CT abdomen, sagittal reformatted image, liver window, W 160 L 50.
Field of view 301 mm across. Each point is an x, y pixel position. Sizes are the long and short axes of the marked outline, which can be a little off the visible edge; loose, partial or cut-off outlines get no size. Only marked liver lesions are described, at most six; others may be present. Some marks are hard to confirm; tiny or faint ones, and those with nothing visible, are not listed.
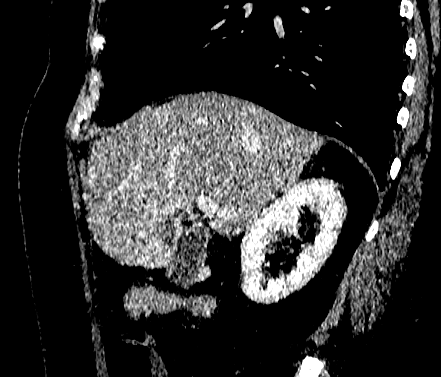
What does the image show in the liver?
A hypoattenuating lesion is seen in the liver.
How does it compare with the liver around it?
It is hypoattenuating to the liver parenchyma by about 30 HU (40 versus 70 HU).
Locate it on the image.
It lies at (168, 228).